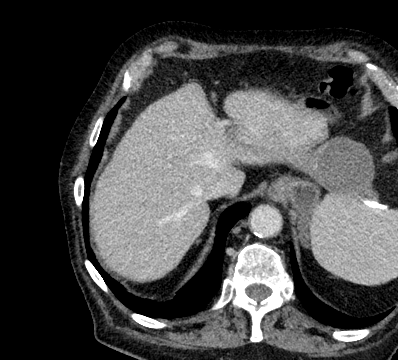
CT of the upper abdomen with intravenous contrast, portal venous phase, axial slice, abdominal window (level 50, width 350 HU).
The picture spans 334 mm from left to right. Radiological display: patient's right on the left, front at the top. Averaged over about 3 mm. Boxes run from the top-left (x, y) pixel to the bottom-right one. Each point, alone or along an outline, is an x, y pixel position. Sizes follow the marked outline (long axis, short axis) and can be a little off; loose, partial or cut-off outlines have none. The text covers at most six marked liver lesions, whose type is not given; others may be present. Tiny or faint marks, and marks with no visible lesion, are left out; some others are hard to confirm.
- Findings: This slice shows a hypoattenuating, poorly enhancing lesion in the left liver lobe, about 5.8 x 4.7 cm.
- Appearance: Its attenuation is about 45 HU; the adjacent liver is about 110 HU.
- Position: 335,137 351,138 361,143 369,151 373,161 374,179 371,185 365,190 360,192 332,191 328,189 317,177 308,174 308,163 311,157 327,140.
- Impression: Hypoattenuating, poorly enhancing lesion in the left liver lobe, 5.8 cm on this slice.